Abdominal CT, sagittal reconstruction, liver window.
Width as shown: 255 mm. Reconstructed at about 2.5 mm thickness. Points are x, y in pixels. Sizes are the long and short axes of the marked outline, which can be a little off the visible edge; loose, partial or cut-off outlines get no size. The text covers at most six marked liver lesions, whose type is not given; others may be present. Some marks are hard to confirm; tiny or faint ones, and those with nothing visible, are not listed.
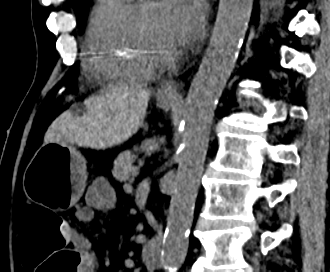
- Findings: A hypoattenuating lesion is seen in the left hepatic lobe; it measures about 1.3 x 1.1 cm on this plane.
- Appearance: It measures about 10 HU against about 65 HU in the liver around it.
- Position: (78, 109).
- Impression: Hypoattenuating lesion in the left hepatic lobe, up to 1.3 cm here.